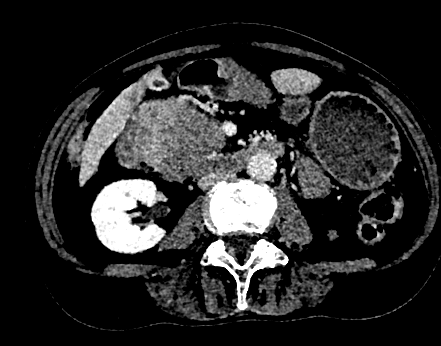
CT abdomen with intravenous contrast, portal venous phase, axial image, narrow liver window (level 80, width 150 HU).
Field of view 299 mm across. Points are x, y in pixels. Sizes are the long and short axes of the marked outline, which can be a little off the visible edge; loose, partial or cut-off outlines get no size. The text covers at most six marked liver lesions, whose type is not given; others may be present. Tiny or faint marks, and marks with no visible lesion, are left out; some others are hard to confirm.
There is an oval hypoattenuating lesion in the liver. This slice passes near its lower end. It measures about 75 HU against about 95 HU in the liver around it. Location on the image: (134, 98).